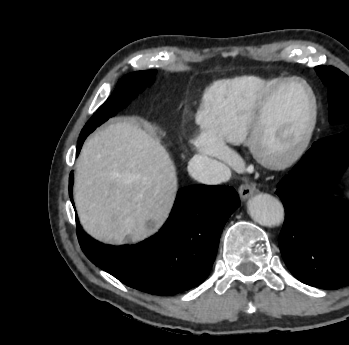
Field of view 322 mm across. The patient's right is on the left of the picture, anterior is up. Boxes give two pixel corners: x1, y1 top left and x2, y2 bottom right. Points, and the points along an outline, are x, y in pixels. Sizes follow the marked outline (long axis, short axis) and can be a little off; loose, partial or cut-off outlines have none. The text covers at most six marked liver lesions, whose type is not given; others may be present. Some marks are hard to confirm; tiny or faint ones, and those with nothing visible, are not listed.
Portal venous CT of the liver, axial image, soft-tissue window, W 400 L 50.
FINDINGS: At least two marked liver lesions are seen on this slice. (1) 1.1 x 1.0 cm hypoattenuating lesion in the right hepatic lobe, toward the back, outline 149,219 154,220 155,222 155,226 152,229 148,229 145,226 145,222. (2) Hypoattenuating lesion, 0.6 cm, in the right hepatic lobe, toward the back, abutting the liver capsule, outline 127,235 130,236 131,239 129,241 125,240 125,237. Lesion 2 is too small to characterize. Lesion 1's attenuation is about 40 HU; the adjacent liver is about 95 HU.
IMPRESSION: Multiple liver lesions in the right lobe, up to 1.1 cm here.